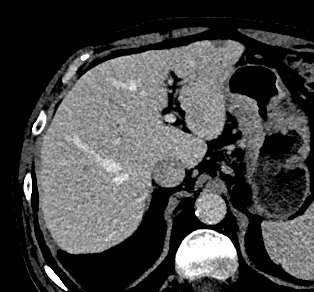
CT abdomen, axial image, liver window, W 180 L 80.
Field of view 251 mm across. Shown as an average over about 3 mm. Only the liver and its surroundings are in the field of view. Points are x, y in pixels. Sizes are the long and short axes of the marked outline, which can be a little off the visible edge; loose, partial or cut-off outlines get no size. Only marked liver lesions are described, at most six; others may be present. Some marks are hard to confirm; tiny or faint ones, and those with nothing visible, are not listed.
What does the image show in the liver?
There is a hypoattenuating lesion in the left lobe, measuring about 14 by 6 mm.
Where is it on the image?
Position: (223, 43).